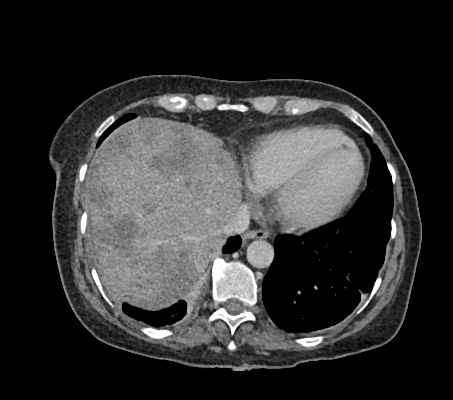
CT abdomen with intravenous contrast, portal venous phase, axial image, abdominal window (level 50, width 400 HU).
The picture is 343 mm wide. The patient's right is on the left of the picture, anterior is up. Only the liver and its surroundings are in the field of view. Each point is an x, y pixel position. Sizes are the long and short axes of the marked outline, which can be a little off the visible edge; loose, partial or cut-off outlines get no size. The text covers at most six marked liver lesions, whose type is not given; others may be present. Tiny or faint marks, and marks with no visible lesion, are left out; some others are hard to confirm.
FINDINGS: There are three marked areas on this slice; they are parts of two liver lesions. (1a) Large hypoattenuating part mostly in the right hepatic lobe, at (164, 273). (1b) Large hypoattenuating part, in the liver, at (179, 154). (2) 9 x 7 mm hypoattenuating lesion in the right liver lobe, at (149, 208). At this size, lesion 2 is too small to characterize. Part 1a is hypoattenuating to the liver parenchyma by about 25 HU (50 versus 75 HU). It could be a cluster of lesions or two adjacent lesions that have merged.
Summary: Multiple liver lesions in both lobes. All are hypoattenuating to the liver.